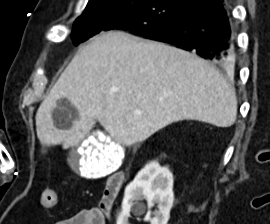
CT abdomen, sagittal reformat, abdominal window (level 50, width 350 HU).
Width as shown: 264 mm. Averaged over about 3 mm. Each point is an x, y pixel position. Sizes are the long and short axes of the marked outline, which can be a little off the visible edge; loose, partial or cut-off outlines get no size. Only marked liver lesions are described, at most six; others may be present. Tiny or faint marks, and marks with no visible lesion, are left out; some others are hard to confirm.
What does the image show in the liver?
A hypoattenuating lesion is seen in the right lobe, anteriorly; it measures about 33 by 26 mm on this plane.
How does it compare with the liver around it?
It is hypoattenuating to the liver parenchyma by about 100 HU (10 versus 110 HU). It is well circumscribed.